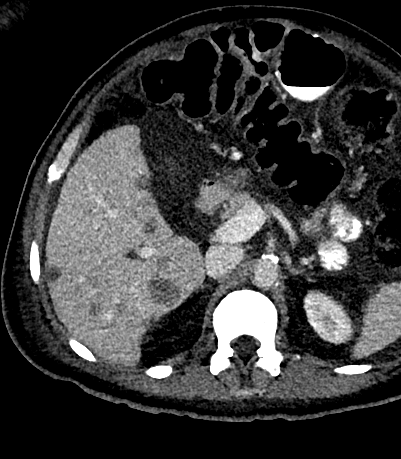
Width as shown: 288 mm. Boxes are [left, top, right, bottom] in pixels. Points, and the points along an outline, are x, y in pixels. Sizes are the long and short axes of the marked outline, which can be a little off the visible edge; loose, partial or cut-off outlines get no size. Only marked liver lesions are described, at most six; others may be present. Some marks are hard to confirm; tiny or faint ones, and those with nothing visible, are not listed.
Abdominal CT with intravenous contrast, portal venous phase, axial image, liver window, W 200 L 90.
- Findings: This slice shows at least six marked liver lesions. (1) Hypoattenuating lesion, 25 x 20 mm, in the right hepatic lobe, outline 156,275 160,275 172,281 177,286 179,290 179,298 175,303 167,305 158,303 153,300 149,290 149,283. (2) Round hypoattenuating, poorly enhancing lesion, 12 x 10 mm, in the right liver lobe, outline 49,267 56,267 60,271 59,277 55,280 49,280 45,277 45,271. (3) 12 x 9 mm hypoattenuating lesion in the right hepatic lobe, outline 150,218 155,219 157,224 153,232 147,233 144,231 144,225. (4) 11 x 9 mm hypoattenuating lesion in the right hepatic lobe, outline 159,257 168,258 167,266 163,270 160,270 156,263. (5) Hypoattenuating lesion in the liver, at (142, 182). It is larger on the slices above. (6) Hypoattenuating lesion, 8 mm, in the right hepatic lobe, posteriorly, outline 92,304 96,304 99,307 96,314 92,314 90,312.
- Appearance: Lesion 1 is hypoattenuating to the liver parenchyma by about 40 HU (65 versus 105 HU).
- Impression: Multiple liver lesions, up to 2.5 cm here. All are hypoattenuating to the liver.